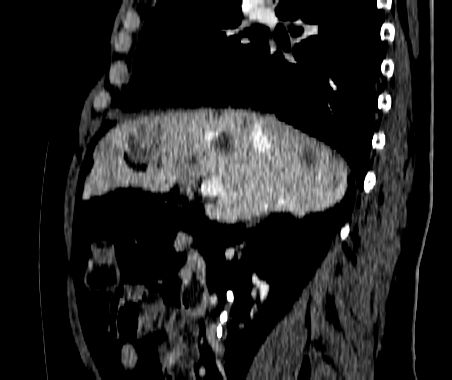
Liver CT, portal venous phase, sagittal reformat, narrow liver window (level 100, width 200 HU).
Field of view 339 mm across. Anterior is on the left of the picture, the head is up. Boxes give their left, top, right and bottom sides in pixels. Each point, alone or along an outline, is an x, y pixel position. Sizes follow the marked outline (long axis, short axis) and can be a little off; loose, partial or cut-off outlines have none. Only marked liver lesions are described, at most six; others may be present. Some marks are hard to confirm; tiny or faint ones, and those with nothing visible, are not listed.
There are five marked areas on this plane; they are parts of four liver lesions. (1a) Oval hypoattenuating part, 35 x 26 mm, in the liver, within left=128, top=120, right=160, bottom=163. (1b) Hypoattenuating part in the liver, at (186, 165). (2) Poorly enhancing, hypoattenuating focal lesion, 18 x 15 mm, in the liver, within left=213, top=132, right=233, bottom=155. (3) 16 x 12 mm ovoid hypoattenuating focal lesion in the right lobe, posteriorly, within left=300, top=148, right=316, bottom=167. (4) Hypoattenuating focal lesion in the liver, at (215, 113). Part 1a's attenuation is about 75 HU; the adjacent liver is about 105 HU.